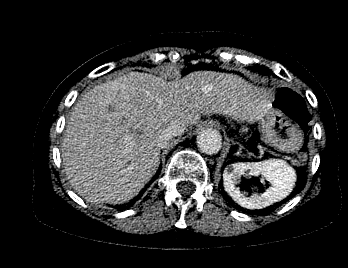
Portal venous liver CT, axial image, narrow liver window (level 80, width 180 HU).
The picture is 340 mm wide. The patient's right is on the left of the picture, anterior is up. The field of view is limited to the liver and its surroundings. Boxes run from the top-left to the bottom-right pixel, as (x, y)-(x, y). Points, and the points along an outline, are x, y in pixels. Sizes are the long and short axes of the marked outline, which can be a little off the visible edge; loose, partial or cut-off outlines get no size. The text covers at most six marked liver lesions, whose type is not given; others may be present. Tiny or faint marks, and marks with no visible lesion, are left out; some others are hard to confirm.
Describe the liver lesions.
Two focal liver lesions are marked on this slice. (1) Hypoattenuating lesion in the right liver lobe, at (138, 132). This slice passes near its upper end. (2) Hypoattenuating lesion in the right liver lobe, at (111, 108). It is larger on the slices below.
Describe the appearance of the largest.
Lesion 1 measures about 70 HU against about 90 HU in the liver around it.